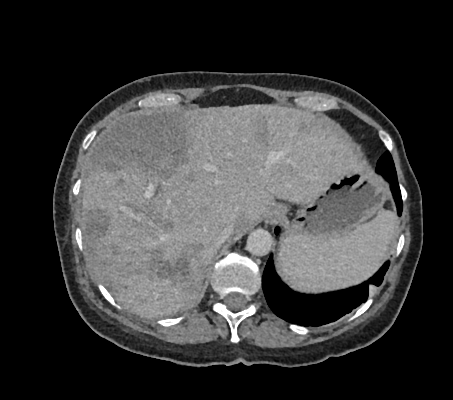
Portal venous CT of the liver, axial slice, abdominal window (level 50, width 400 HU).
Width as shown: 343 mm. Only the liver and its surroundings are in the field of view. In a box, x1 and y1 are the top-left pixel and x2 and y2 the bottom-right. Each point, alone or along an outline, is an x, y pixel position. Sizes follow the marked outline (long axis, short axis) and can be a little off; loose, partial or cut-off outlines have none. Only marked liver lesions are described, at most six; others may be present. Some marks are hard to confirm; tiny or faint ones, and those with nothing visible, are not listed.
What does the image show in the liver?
This slice shows at least seven marked areas, which belong to at least three liver lesions. (1a) 7.8 x 5.6 cm ovoid poorly enhancing, hypoattenuating part in the liver, outline 156,111 179,112 182,114 185,120 190,138 190,147 188,151 188,161 182,168 170,177 166,179 160,179 150,176 133,166 126,166 116,171 108,171 93,166 89,157 90,151 95,141 113,123 132,115 146,114. (1b) Hypoattenuating, poorly enhancing part mainly in the right lobe, at (177, 269). (1c) Lobulated poorly enhancing, hypoattenuating part in the right lobe, at (96, 221). (2) Hypoattenuating focal lesion, 1.8 x 1.0 cm, in the left lobe, outline 260,118 264,120 267,130 267,137 264,141 259,141 255,137 257,122. (3) Hypoattenuating focal lesion in the liver, at (242, 222). (1d) Hypoattenuating part, 0.9 cm, in the right hepatic lobe, outline 165,220 172,223 172,226 169,229 164,229 161,225 161,222.
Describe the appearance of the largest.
Part 1a is hypoattenuating to the liver parenchyma by about 30 HU (45 versus 75 HU).